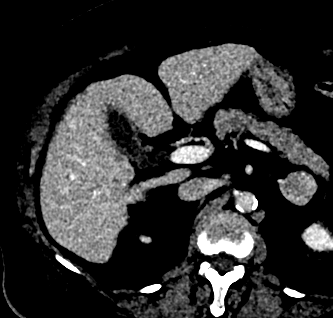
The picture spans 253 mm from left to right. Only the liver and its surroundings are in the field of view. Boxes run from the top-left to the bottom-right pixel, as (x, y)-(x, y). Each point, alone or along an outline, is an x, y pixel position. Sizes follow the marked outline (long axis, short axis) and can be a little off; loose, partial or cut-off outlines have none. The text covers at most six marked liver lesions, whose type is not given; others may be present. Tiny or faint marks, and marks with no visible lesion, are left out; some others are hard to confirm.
CT of the upper abdomen, portal venous phase, axial image, narrow liver window (level 100, width 180 HU).
There is a hypoattenuating focal lesion in the right hepatic lobe. This slice passes near its lower end. Location on the image: (119, 158).